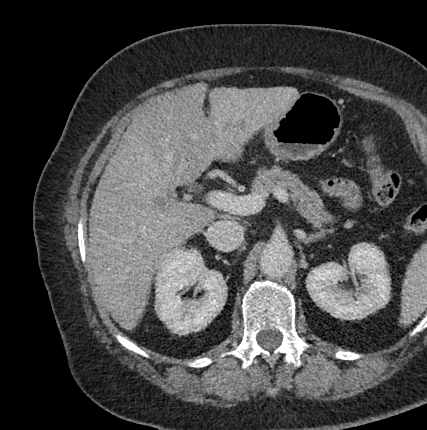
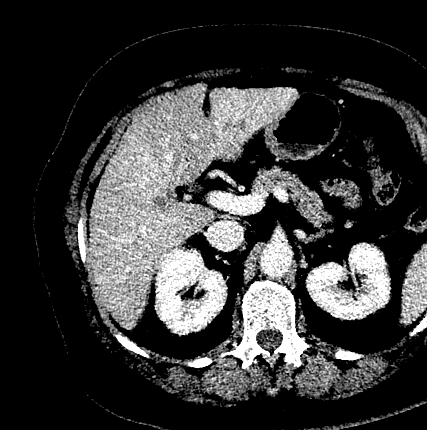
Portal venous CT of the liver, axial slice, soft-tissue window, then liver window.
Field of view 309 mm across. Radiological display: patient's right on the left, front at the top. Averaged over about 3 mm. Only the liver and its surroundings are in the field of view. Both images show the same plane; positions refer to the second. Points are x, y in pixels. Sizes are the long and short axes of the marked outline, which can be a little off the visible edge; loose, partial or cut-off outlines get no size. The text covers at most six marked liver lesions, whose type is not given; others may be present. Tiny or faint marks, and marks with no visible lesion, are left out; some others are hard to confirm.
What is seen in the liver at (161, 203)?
Ovoid hypoattenuating lesion in the right lobe, about 11 x 8 mm. Its attenuation is about 40 HU; the adjacent liver is about 80 HU.
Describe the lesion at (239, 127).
Hypoattenuating lesion in the left liver lobe. It is larger on the slices above. It is hypoattenuating to the liver parenchyma by about 25 HU (60 versus 85 HU).